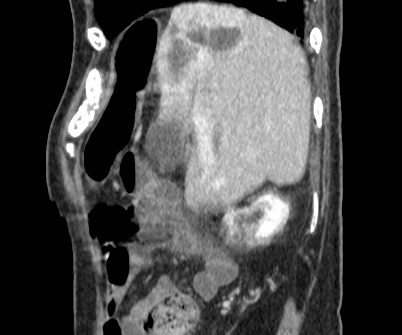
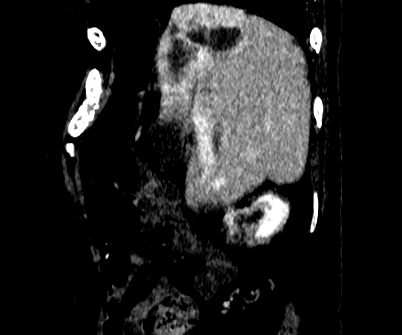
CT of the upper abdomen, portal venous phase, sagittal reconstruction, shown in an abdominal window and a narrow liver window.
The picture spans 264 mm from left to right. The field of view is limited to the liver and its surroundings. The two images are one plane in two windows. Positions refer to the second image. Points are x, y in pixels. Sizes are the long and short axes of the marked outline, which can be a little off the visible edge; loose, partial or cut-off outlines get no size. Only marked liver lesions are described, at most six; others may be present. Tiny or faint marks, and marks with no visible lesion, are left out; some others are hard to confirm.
- Findings: Large lobulated heterogeneously enhancing mass in the right lobe.
- Appearance: It is partially enhancing, ranging from about 25 to 175 HU. Its outline is notched, as when neighboring lesions touch.
- Position: It lies at (196, 24).
- Impression: Large lobulated heterogeneously enhancing mass in the right lobe on this plane.